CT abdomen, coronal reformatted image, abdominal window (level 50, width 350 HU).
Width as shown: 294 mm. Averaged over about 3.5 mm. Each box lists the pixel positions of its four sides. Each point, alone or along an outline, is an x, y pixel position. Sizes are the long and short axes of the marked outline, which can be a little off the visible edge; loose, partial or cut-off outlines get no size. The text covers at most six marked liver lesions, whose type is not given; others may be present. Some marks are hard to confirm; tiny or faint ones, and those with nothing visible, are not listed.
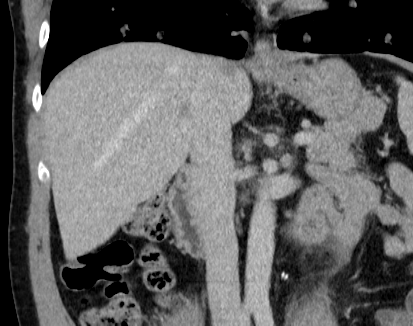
On this image: This plane shows two marked liver lesions. (1) 1.2 x 1.1 cm rounded hypoattenuating lesion in the liver, abutting the liver capsule, within left=221, top=62, right=237, bottom=76. (2) 1.0 x 0.9 cm rounded hypoattenuating focal lesion in the liver, within left=179, top=104, right=190, bottom=116. Lesion 1 measures about 55 HU against about 95 HU in the liver around it.
IMPRESSION: Multiple liver lesions, up to 1.2 cm here.